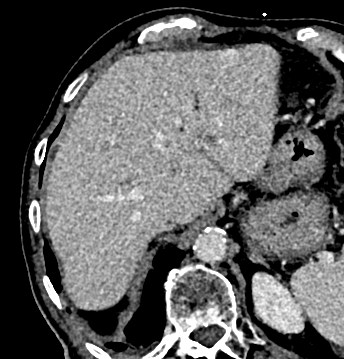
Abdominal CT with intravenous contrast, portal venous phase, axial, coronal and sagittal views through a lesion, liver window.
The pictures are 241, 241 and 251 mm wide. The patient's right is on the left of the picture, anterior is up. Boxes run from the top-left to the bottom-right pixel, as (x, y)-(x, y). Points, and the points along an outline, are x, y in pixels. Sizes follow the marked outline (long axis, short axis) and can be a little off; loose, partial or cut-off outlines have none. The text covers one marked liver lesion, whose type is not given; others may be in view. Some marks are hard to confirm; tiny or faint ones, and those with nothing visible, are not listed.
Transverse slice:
There is an ovoid hyperattenuating lesion in the left hepatic lobe, measuring about 1.5 x 1.1 cm. It is hyperattenuating to the liver parenchyma by about 20 HU (115 versus 95 HU). Its edge follows (227, 49) (235, 49) (239, 56) (238, 60) (233, 63) (224, 63) (220, 61) (220, 51).
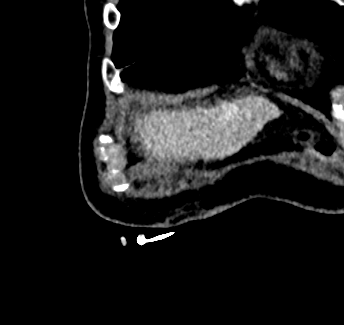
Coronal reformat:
1.4 x 0.9 cm. Its edge follows (226, 110) (236, 110) (236, 116) (232, 121) (220, 121) (221, 114).
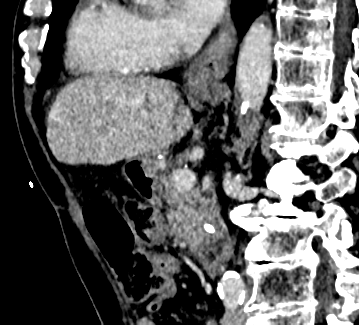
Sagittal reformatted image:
1.0 x 0.9 cm. Its edge follows (52, 110) (60, 110) (60, 121) (50, 121) (49, 116).
Summary: The lesion is 1.4 x 1.1 x 0.8 cm in extent (transverse x anteroposterior x craniocaudal), about 0.61 mL.